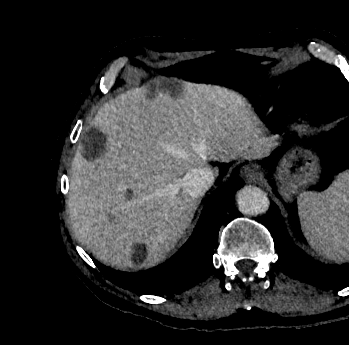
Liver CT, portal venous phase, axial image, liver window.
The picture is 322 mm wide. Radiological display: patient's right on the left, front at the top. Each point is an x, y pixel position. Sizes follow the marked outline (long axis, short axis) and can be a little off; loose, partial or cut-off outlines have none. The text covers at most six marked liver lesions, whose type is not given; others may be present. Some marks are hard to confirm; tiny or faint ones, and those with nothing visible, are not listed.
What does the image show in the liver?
Five marked liver lesions are seen on this slice. (1) Poorly enhancing, hypoattenuating lesion, in the right hepatic lobe, at (93, 142). It is larger on the slices below. (2) Hypoattenuating, poorly enhancing lesion, in the liver, at (174, 88). It is larger on the slices below. (3) Poorly enhancing, hypoattenuating focal lesion in the right hepatic lobe, toward the back, at (139, 251). It is larger on the slices below. (4) Rounded hypoattenuating focal lesion, 10 by 8 mm, in the right hepatic lobe, at (129, 193). (5) Hypoattenuating lesion, in the right hepatic lobe, at (111, 217). It is larger on the slices above.
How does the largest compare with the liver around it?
Lesion 1 measures about 50 HU against about 105 HU in the liver around it.